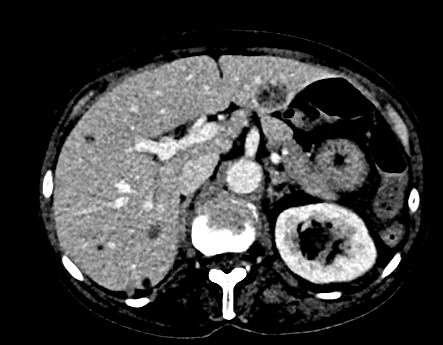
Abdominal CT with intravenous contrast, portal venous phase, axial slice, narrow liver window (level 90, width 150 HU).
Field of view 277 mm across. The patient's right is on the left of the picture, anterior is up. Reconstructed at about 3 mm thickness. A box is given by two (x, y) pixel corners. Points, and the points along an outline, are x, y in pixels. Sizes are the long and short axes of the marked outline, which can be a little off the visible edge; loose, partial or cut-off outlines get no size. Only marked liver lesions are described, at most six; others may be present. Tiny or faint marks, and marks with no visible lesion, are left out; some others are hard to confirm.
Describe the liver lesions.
Five focal liver lesions are marked on this slice. (1) 20 by 16 mm hypoattenuating, poorly enhancing lesion in the left liver lobe, outline (277, 83) (283, 84) (286, 87) (287, 97) (285, 101) (274, 107) (261, 105) (257, 100) (259, 88) (266, 84). (2) 9 mm hypoattenuating focal lesion in the right hepatic lobe, toward the back, outline (154, 225) (159, 227) (160, 232) (157, 237) (150, 238) (147, 233) (150, 227). (3) Hypoattenuating lesion, 6 mm, in the right liver lobe, within (85, 135)-(94, 142). (4) Hypoattenuating lesion, in the right hepatic lobe, toward the back, subcapsular, at (146, 282). This slice passes near its upper end. (5) 4 mm hypoattenuating lesion in the right liver lobe, posteriorly, within (97, 245)-(102, 249). At this size, lesions 3 and 5 are too small to characterize.
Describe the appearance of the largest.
Lesion 1 is hypoattenuating to the liver parenchyma by about 45 HU (60 versus 105 HU).